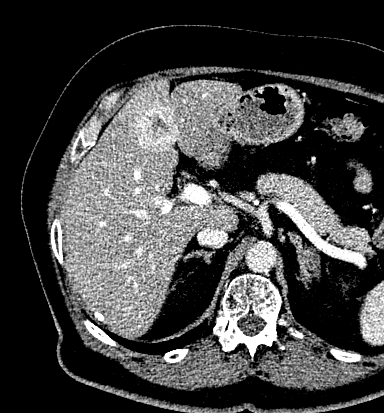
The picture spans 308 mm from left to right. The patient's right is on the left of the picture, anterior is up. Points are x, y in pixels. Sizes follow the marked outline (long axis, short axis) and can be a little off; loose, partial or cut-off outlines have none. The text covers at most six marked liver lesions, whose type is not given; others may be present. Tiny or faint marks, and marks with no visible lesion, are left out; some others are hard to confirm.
CT of the upper abdomen with intravenous contrast, portal venous phase, transverse slice, liver window, W 200 L 60.
Description: Rounded lesion with heterogeneous contrast enhancement in the liver, about 3.3 x 3.0 cm. Its values run from about 60 to 145 HU.
IMPRESSION: Rounded lesion with heterogeneous contrast enhancement in the liver, 3.3 cm on this slice.